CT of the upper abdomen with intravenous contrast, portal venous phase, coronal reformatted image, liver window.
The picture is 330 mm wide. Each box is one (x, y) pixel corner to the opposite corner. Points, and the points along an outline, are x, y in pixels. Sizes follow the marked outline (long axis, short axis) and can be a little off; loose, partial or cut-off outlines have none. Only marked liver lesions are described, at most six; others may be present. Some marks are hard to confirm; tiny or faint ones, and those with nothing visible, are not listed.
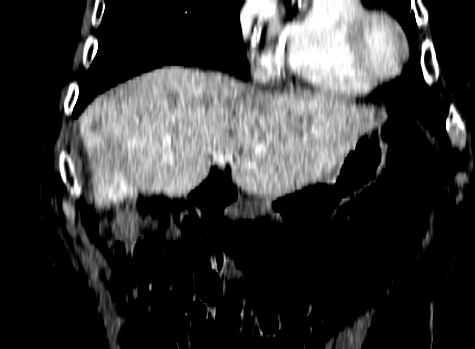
- Findings: This plane shows at least five marked areas, which belong to at least four liver lesions. (1) Hypoattenuating mass lesion in the left liver lobe, at (247, 97). (2a) Mildly hypoattenuating part mainly in the right lobe, at (114, 155). Only its margin lies in this plane. (3) Hypoattenuating lesion, 1.1 x 0.9 cm, in the liver, outline 168,90 177,90 178,100 176,103 168,103. (2b) Hypoattenuating part, in the right lobe, at (96, 125). This plane passes near its edge. (4) Hypoattenuating lesion in the left lobe, at (375, 112).
- Appearance: Lesion 1 measures about 85 HU against about 105 HU in the liver around it. It may consist of adjoining lesions.
- Impression: Multiple liver lesions in both lobes. All are hypoattenuating to the liver.